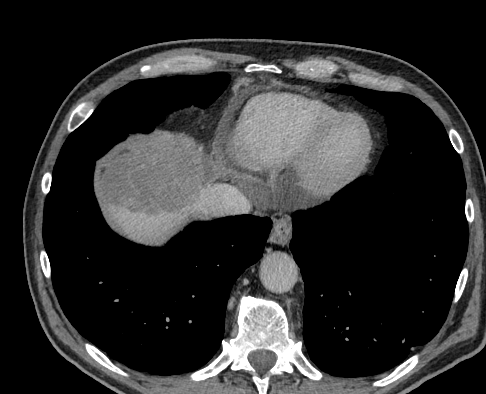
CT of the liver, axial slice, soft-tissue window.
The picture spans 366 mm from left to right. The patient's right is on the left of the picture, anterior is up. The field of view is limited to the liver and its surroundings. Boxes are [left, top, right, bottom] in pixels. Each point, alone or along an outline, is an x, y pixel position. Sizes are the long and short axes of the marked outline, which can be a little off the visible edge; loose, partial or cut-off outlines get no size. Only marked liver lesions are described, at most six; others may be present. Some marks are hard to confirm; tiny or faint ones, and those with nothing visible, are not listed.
This slice shows a large hypoattenuating lesion in the liver. It measures about 50 HU against about 75 HU in the liver around it. Position: (166, 181).